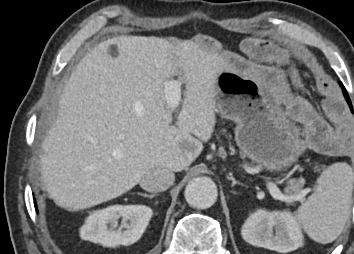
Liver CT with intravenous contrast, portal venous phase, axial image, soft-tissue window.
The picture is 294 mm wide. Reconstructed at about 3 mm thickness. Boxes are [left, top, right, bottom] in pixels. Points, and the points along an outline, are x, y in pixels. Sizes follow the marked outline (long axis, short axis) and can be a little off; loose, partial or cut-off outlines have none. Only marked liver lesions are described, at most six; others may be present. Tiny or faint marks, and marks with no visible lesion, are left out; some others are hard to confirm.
On this image: Two focal liver lesions are marked on this slice. (1) Hypoattenuating lesion, 11 by 9 mm, in the liver, within [107, 45, 118, 57]. (2) Hypoattenuating focal lesion, in the liver, at (185, 145). This slice passes near its lower end. Lesion 1's attenuation is about 0 HU; the adjacent liver is about 105 HU. It is well circumscribed.
IMPRESSION: Multiple liver lesions.